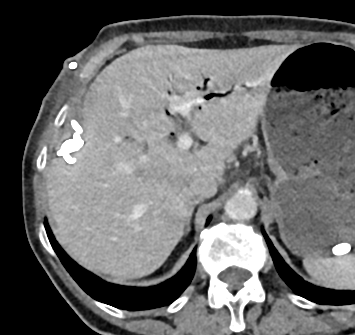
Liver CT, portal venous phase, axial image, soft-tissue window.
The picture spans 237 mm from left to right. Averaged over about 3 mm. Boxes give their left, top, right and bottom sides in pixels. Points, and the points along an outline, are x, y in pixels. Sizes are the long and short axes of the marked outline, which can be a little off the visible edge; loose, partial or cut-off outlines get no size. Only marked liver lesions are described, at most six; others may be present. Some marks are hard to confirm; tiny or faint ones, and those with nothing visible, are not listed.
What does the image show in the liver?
Markedly hyperattenuating mass in the right liver lobe, about 3.0 x 1.4 cm overall.
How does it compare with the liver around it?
It may consist of adjoining lesions. A markedly hyperattenuating focus of over 1000 HU lies within it at (72, 145).
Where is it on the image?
Its outline runs through (74, 120) (77, 120) (81, 126) (81, 137) (85, 142) (75, 152) (73, 161) (70, 163) (65, 163) (61, 157) (55, 156) (54, 150) (58, 149) (62, 143) (66, 142) (72, 135) (73, 126) (71, 122).